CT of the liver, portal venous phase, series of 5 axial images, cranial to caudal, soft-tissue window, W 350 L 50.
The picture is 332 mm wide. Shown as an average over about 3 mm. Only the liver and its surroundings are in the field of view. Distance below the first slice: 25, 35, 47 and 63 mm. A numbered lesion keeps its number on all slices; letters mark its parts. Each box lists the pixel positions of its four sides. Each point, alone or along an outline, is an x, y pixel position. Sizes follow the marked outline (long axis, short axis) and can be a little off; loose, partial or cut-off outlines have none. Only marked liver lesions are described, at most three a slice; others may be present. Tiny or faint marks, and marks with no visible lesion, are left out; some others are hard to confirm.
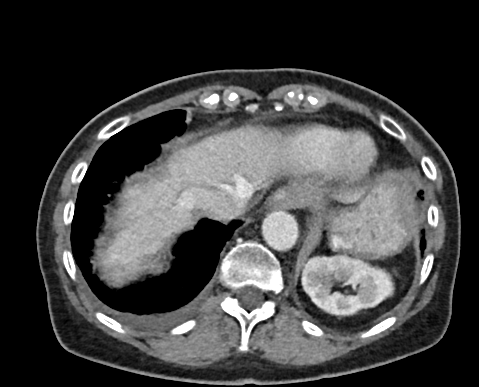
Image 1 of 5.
No liver lesion is outlined on this slice.
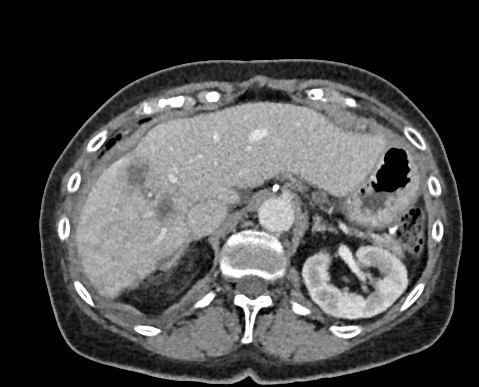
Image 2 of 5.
Two focal liver lesions are marked on this slice. (1) 2.0 x 1.9 cm round hypoattenuating, poorly enhancing lesion in the right liver lobe, within left=122, top=158, right=148, bottom=186. (2) 1.6 x 1.2 cm hypoattenuating lesion in the right liver lobe, within left=157, top=198, right=173, bottom=219. Lesion 1 measures about 40 HU against about 105 HU in the liver around it.
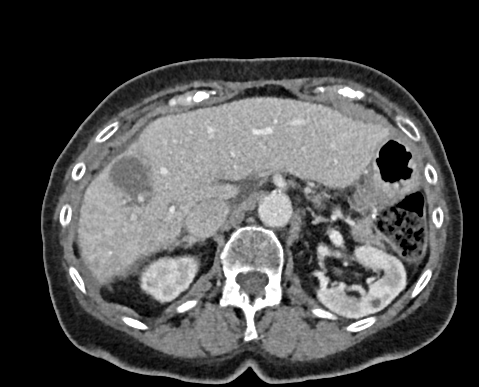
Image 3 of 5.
(1) An ovoid poorly enhancing, hypoattenuating mass lesion is seen in the right hepatic lobe; it measures about 3.2 x 2.5 cm on this slice. It measures about 35 HU against about 105 HU in the liver around it. It lies within left=109, top=156, right=151, bottom=195.
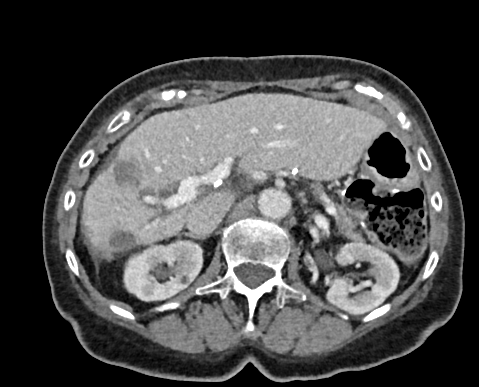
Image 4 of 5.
This slice shows two marked liver lesions. (1) 2.1 x 1.9 cm round hypoattenuating, poorly enhancing lesion in the right liver lobe, within left=113, top=161, right=139, bottom=185. (3) 1.8 x 1.4 cm poorly enhancing, hypoattenuating lesion in the right liver lobe, posteriorly, within left=109, top=230, right=134, bottom=249. Lesion 1 measures about 50 HU against about 105 HU in the liver around it.
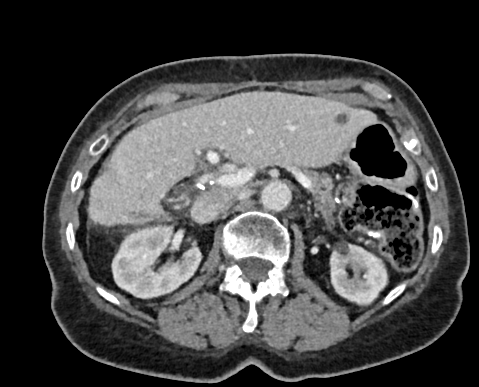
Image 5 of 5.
(4) There is a hypoattenuating lesion in the left hepatic lobe, measuring about 0.9 cm. It is too small to characterize. Location on the image: left=335, top=113, right=347, bottom=124.
Summary: The scan holds four marked liver lesions in both lobes. The largest has a longest axial diameter of 32 mm over all slices, spans 34 mm from top to bottom and holds about 12 mL. Total marked lesion volume is about 16 mL.